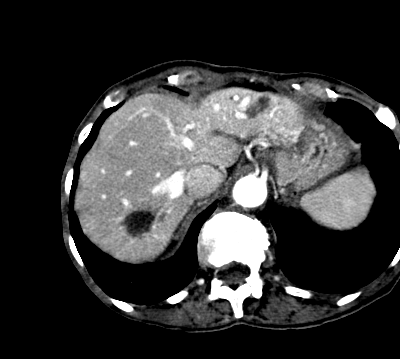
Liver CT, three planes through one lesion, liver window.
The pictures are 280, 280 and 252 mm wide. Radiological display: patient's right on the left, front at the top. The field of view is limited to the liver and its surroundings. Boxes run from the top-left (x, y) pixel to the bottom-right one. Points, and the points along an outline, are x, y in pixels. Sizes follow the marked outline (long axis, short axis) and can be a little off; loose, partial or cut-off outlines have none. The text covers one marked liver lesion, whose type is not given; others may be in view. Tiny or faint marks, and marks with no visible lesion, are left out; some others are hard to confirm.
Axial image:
There is a hypoattenuating lesion in the left liver lobe, measuring about 20 x 10 mm. It is hypoattenuating to the liver parenchyma by about 65 HU (70 versus 135 HU). Its margin is well defined. Location on the image: (246, 96) to (269, 117).
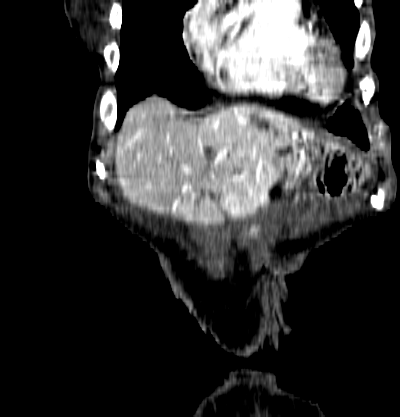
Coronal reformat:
16 x 11 mm. Position: (249, 114) to (269, 131).
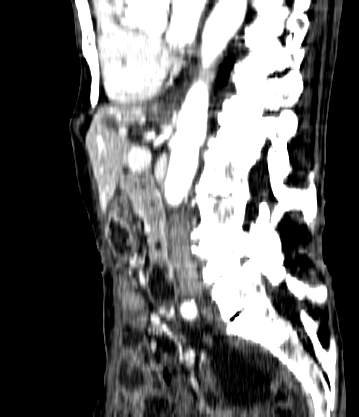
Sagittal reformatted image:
14 x 12 mm. Its bounding box is (100, 114) to (117, 131).
Impression: The lesion is 1.7 x 1.6 x 1.2 cm in extent (transverse x anteroposterior x craniocaudal), about 1.3 mL.